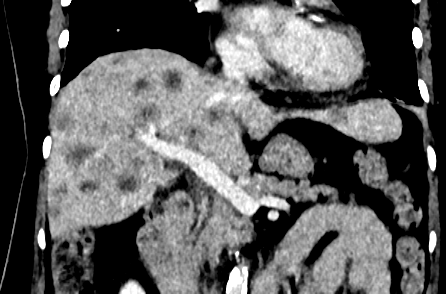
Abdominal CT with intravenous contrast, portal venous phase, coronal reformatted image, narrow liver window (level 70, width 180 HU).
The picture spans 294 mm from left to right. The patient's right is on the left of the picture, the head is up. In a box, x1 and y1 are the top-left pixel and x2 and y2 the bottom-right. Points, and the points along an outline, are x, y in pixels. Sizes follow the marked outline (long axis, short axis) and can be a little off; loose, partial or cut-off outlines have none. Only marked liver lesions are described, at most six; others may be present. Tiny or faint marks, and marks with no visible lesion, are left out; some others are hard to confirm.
Description: There are 13 marked areas on this plane; they are parts of 11 liver lesions. (1a) Hypoattenuating part in the right lobe, at (79, 156). (2a) 15 by 14 mm rounded hypoattenuating, poorly enhancing part in the right liver lobe, outline 123,174 132,174 138,180 138,187 131,193 123,193 117,187 117,179. (3) Round poorly enhancing, hypoattenuating lesion, 15 by 14 mm, in the liver, outline 169,70 176,70 181,74 182,84 177,90 169,90 164,87 163,76 166,71. (4) 13 by 12 mm poorly enhancing, hypoattenuating focal lesion in the right lobe, outline 140,77 143,77 151,83 149,93 139,94 135,93 133,90 133,83. (5) 13 by 12 mm round poorly enhancing, hypoattenuating lesion in the right liver lobe, outline 143,106 152,106 155,111 154,117 150,122 144,123 138,119 137,114 139,109. (6) 11 by 10 mm hypoattenuating lesion in the left lobe, outline 335,106 343,109 345,112 344,119 339,122 335,122 330,114 331,109. Part 1a measures about 70 HU against about 100 HU in the liver around it. It enhances only in part, measuring from about 35 to 100 HU. It may consist of adjoining lesions.
Impression: Multiple liver lesions in both lobes. All are hypoattenuating to the liver.